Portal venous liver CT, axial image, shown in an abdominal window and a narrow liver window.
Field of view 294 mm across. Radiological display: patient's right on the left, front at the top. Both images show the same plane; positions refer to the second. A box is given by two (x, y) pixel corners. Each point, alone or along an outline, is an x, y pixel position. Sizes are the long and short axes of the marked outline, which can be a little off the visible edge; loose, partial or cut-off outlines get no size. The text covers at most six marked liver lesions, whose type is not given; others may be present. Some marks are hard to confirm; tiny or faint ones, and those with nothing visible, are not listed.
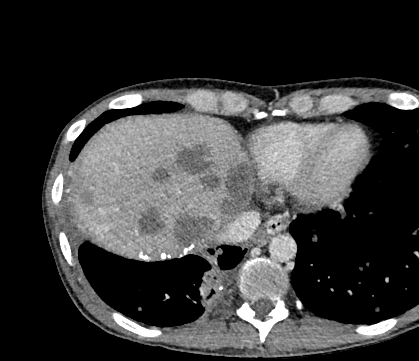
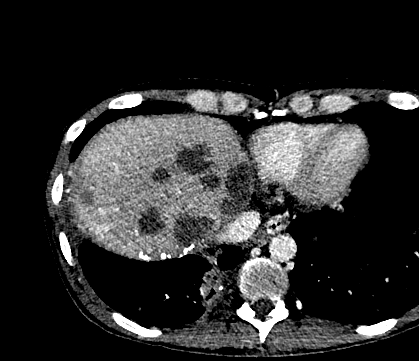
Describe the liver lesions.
There are five marked areas on this slice; they are parts of four liver lesions. (1a) Hypoattenuating, poorly enhancing part in the liver, 61 by 37 mm overall, outline (198, 144) (208, 148) (210, 157) (219, 173) (239, 162) (246, 162) (254, 166) (256, 185) (246, 206) (236, 216) (227, 218) (220, 213) (218, 205) (224, 195) (221, 188) (210, 191) (204, 190) (195, 175) (181, 169) (177, 165) (177, 154) (184, 148). (2) 31 by 23 mm poorly enhancing, hypoattenuating lesion mostly in the right hepatic lobe, within (172, 214)-(213, 248). (1b) 21 by 20 mm hypoattenuating part in the right lobe, posteriorly, within (137, 208)-(165, 236). (3) 13 by 11 mm hypoattenuating lesion in the right hepatic lobe, within (152, 167)-(169, 182). (4) Oval hypoattenuating lesion in the right hepatic lobe, at (86, 197). This slice passes near its upper end.
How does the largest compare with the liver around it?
Part 1a measures about 40 HU against about 100 HU in the liver around it. It could be a cluster of lesions or two adjacent lesions that have merged.